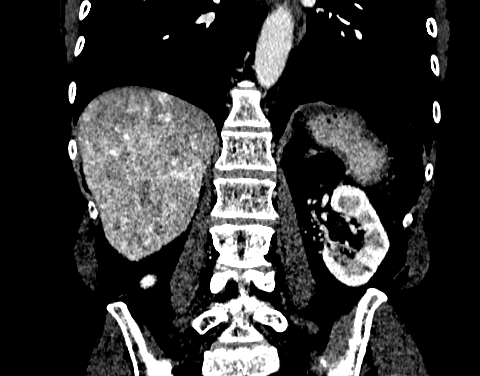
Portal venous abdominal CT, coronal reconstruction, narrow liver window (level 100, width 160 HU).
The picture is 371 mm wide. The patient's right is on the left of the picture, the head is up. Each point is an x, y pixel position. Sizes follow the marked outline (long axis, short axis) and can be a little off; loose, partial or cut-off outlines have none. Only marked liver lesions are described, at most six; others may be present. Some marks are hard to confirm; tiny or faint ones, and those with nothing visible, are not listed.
There are at least three marked areas on this plane; they are parts of at least two liver lesions. (1a) Heterogeneously enhancing part in the right liver lobe, at (132, 228). (1b) Faintly hypoattenuating part mainly in the right lobe, at (187, 203). (2) Hypoattenuating lesion, in the right hepatic lobe, at (110, 171). Part 1a could be a cluster of lesions or two adjacent lesions that have merged.